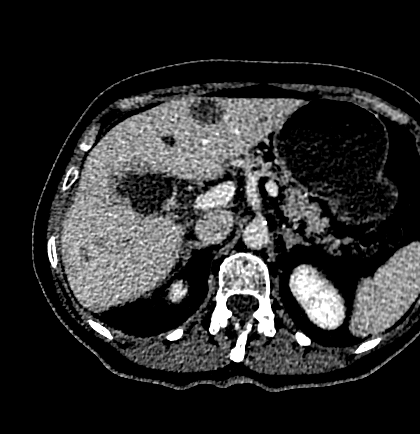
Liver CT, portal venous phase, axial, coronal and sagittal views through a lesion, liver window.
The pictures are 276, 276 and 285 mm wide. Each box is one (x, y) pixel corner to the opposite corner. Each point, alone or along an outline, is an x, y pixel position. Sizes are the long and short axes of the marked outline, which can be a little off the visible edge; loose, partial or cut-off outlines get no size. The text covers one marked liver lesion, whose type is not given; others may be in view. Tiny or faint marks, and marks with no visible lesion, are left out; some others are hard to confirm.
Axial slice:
Hypoattenuating, poorly enhancing lesion mostly in the left hepatic lobe, about 2.2 x 1.8 cm. It is hypoattenuating to the liver parenchyma by about 65 HU (40 versus 105 HU). It lies within (190, 97) to (223, 124).
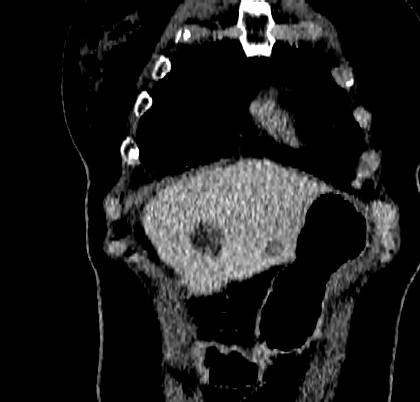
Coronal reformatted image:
2.5 x 2.2 cm. Its bounding box is (190, 223) to (223, 255).
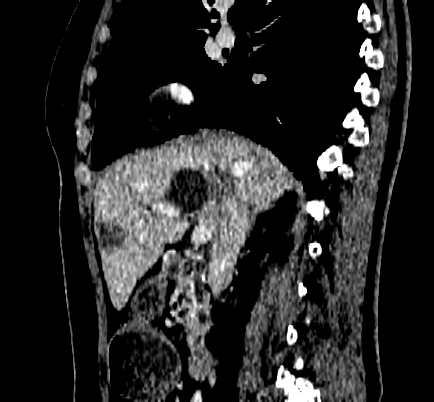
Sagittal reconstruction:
2.2 x 1.9 cm. Position: (96, 223) to (124, 255).
IMPRESSION: The lesion is 2.2 x 1.9 x 2.2 cm in extent (transverse x anteroposterior x craniocaudal), about 4.8 mL.